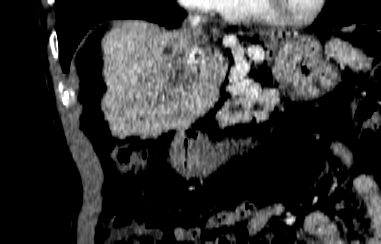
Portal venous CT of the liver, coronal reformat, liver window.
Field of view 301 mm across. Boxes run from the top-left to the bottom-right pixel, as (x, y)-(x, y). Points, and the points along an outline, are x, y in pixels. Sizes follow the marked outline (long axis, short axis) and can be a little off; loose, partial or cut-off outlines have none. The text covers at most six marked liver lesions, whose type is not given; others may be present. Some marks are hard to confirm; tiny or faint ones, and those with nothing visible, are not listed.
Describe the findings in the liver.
There is a faintly hypoattenuating mass lesion in the liver.
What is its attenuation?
It measures about 80 HU against about 95 HU in the liver around it. It enhances unevenly, from about 45 to 105 HU. Its outline is notched, as when neighboring lesions touch.
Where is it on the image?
Location on the image: (161, 87).